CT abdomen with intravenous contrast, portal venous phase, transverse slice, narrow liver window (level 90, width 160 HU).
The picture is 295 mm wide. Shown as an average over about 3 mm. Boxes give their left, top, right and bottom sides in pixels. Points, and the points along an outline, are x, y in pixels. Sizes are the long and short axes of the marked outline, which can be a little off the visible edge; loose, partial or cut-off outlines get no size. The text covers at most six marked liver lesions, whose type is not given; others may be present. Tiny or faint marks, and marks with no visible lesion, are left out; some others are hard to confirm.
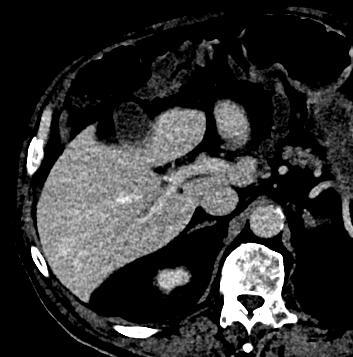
{"findings": "This slice shows a hypoattenuating lesion in the liver, about 6 mm. It is too small to characterize.", "position": "It lies within left=177, top=187, right=183, bottom=193.", "impression": "Hypoattenuating lesion in the liver, up to 6 mm here."}